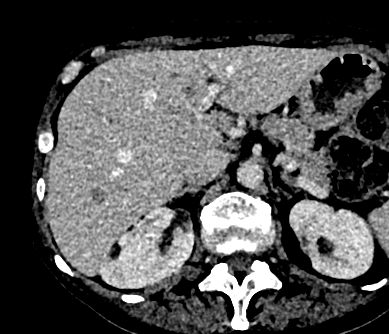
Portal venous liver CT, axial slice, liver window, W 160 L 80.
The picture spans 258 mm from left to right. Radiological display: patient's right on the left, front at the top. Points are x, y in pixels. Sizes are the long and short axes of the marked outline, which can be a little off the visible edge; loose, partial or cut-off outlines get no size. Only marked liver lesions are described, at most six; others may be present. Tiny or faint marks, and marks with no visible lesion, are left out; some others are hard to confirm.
Description: This slice shows at least two marked liver lesions. (1) Hypoattenuating lesion, 1.1 x 0.9 cm, in the right hepatic lobe, at (98, 195). (2) Hypoattenuating focal lesion, 0.9 cm, in the liver, at (190, 90). Lesion 1 is hypoattenuating to the liver parenchyma by about 30 HU (65 versus 95 HU).
Impression: Multiple liver lesions, up to 1.1 cm here.